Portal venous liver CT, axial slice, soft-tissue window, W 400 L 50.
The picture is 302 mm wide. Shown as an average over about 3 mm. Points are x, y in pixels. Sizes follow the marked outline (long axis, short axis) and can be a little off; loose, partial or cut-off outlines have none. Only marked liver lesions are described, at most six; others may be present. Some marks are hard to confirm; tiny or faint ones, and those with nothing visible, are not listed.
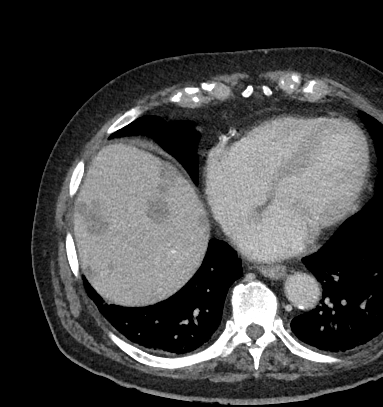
Findings: This slice shows four marked areas, which belong to three liver lesions. (1a) Hypoattenuating, poorly enhancing part mainly in the right lobe, 4.7 x 2.0 cm overall, at (158, 210). (1b) Ovoid hypoattenuating part, 3.1 x 2.1 cm, in the right lobe, at (94, 215). (2) Poorly enhancing, hypoattenuating lesion in the right liver lobe, posteriorly, subcapsular, at (90, 272). It is larger on the slices below. (3) Hypoattenuating lesion, 0.9 x 0.7 cm, in the liver, at (202, 221). Part 1a is hypoattenuating to the liver parenchyma by about 35 HU (60 versus 95 HU). Its outline is notched, as when neighboring lesions touch.
Conclusion: Multiple liver lesions, up to 4.7 cm here. All are hypoattenuating to the liver.